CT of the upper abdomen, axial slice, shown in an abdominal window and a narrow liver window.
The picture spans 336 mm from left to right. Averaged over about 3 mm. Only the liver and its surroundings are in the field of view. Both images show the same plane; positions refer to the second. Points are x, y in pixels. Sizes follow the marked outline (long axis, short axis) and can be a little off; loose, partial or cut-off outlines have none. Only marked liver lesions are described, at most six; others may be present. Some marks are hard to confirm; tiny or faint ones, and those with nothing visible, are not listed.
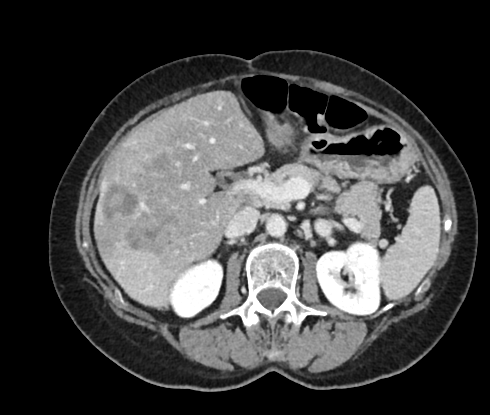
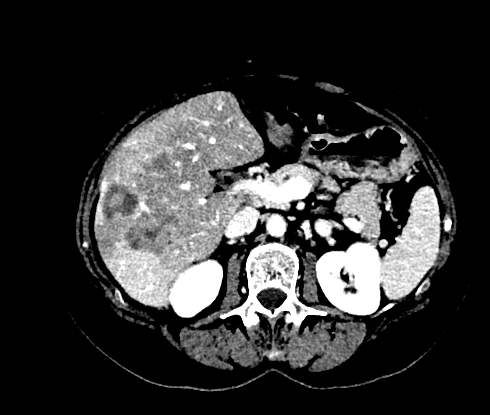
FINDINGS: There are three marked areas on this slice; they are parts of two liver lesions. (1a) Ovoid faintly hypoattenuating part, 42 by 31 mm, in the right hepatic lobe, at (154, 231). (1b) Rounded hypoattenuating part, 26 by 22 mm, in the right hepatic lobe, at (117, 201). (2) Oval hypoattenuating focal lesion, in the right lobe, at (159, 163). This slice passes near its upper end. Part 1a measures about 85 HU against about 100 HU in the liver around it.
Impression: Multiple liver lesions in the right lobe, up to 4.2 cm here. All are hypoattenuating to the liver.